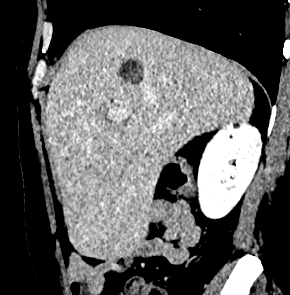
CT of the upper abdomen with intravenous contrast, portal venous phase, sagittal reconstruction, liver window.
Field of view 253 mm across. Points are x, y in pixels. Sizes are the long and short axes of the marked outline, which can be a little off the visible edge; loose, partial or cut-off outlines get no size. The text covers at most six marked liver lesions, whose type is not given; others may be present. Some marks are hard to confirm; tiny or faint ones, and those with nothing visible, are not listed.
- Findings: Rounded hypoattenuating lesion in the right lobe, about 2.2 x 2.1 cm.
- Appearance: It measures about 40 HU against about 100 HU in the liver around it. It is well circumscribed.
- Impression: Rounded hypoattenuating lesion, 2.2 cm, in the right lobe.